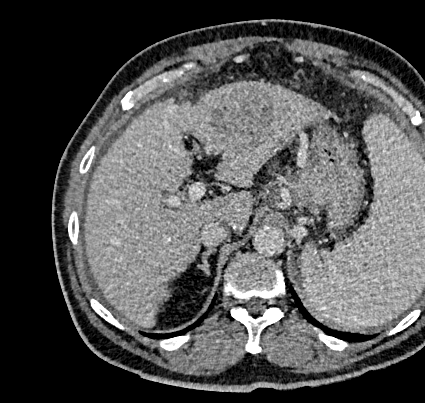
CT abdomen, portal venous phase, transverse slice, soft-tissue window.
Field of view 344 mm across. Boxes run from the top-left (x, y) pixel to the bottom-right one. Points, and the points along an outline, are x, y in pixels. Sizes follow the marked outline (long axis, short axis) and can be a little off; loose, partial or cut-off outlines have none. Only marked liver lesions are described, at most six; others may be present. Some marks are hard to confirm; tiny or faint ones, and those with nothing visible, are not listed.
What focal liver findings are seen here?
There is a rounded hypoattenuating mass in the left liver lobe, measuring about 60 x 54 mm.
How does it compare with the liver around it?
It is hypoattenuating to the liver parenchyma by about 25 HU (75 versus 100 HU). It shows heterogeneous contrast enhancement, from about 40 to 110 HU.
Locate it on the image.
Location on the image: (209, 83) to (281, 149).